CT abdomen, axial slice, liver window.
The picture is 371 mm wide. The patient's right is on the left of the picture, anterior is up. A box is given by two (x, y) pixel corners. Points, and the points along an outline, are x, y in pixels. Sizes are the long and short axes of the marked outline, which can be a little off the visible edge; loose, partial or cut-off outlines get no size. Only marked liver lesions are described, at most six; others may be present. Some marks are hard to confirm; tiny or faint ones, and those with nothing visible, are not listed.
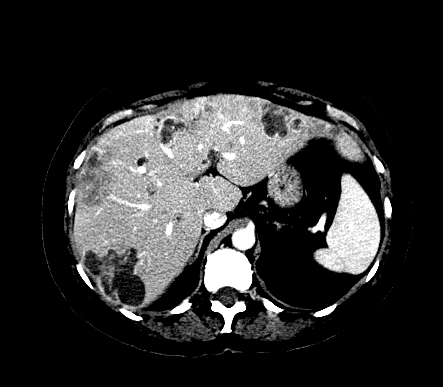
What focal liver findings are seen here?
This slice shows at least eight marked areas, which belong to at least seven liver lesions. (1) Hypoattenuating lesion, 62 x 44 mm, in the right liver lobe, within (82, 248)-(144, 305). (2) Hypoattenuating mass lesion, 46 x 21 mm, in the right liver lobe, within (81, 152)-(106, 205). (3a) Ovoid hypoattenuating part in the left hepatic lobe, at (276, 121). This slice passes near its upper end. (3b) Hypoattenuating part in the liver, at (171, 125). It is larger on the slices below. (4) Hypoattenuating lesion, in the left hepatic lobe, at (212, 155). It is larger on the slices above. (5) Hypoattenuating focal lesion, in the left lobe, at (333, 131).
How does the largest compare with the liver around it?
Lesion 1 measures about 30 HU against about 100 HU in the liver around it. It is heterogeneous, ranging from about 5 to 80 HU. It is well defined.